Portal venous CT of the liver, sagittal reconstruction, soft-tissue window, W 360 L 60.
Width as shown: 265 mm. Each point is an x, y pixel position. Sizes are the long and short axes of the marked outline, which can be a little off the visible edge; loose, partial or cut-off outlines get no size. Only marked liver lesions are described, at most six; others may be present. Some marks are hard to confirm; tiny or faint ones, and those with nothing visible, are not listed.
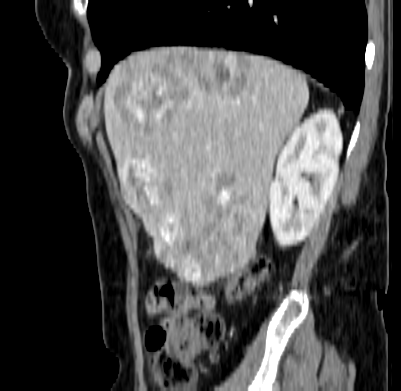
There are three marked areas on this plane; they are parts of two liver lesions. (1) Large heterogeneously enhancing mass lesion mostly in the right hepatic lobe, at (198, 241). (2a) 5.0 x 4.8 cm part with heterogeneous contrast enhancement in the liver, at (148, 96). (2b) Lobulated hypoattenuating part mostly in the right hepatic lobe, subcapsular, at (216, 70). Lesion 1 ranges from about 80 to 180 HU. Its outline is notched, as when neighboring lesions touch.